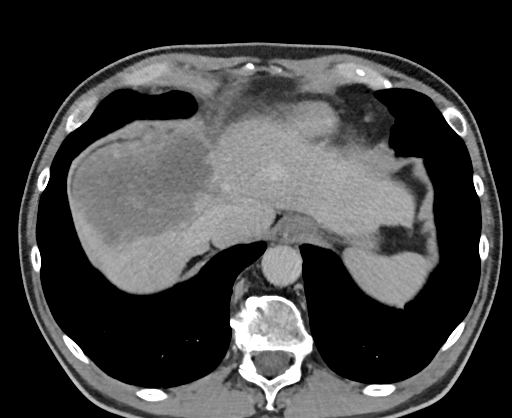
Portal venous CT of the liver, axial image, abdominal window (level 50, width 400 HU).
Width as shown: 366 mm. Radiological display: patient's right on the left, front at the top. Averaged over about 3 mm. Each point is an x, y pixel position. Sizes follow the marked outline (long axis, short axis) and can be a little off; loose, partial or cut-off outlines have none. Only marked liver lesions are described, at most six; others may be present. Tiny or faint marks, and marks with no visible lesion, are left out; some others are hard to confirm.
On this image: A poorly enhancing, hypoattenuating mass is seen mainly in the right lobe; it measures about 104 by 72 mm on this slice. It measures about 45 HU against about 95 HU in the liver around it.
IMPRESSION: Poorly enhancing, hypoattenuating mass mainly in the right lobe, up to 10.4 cm here.